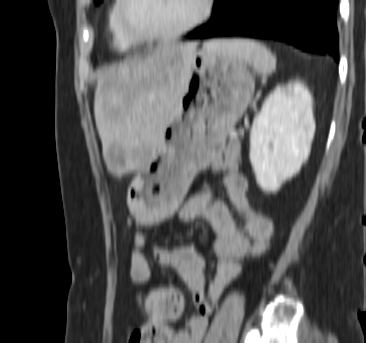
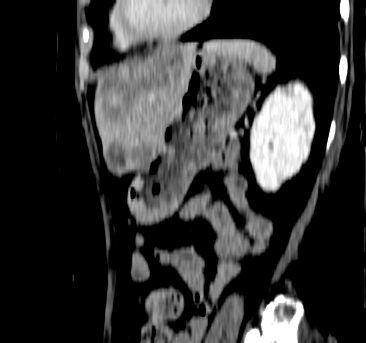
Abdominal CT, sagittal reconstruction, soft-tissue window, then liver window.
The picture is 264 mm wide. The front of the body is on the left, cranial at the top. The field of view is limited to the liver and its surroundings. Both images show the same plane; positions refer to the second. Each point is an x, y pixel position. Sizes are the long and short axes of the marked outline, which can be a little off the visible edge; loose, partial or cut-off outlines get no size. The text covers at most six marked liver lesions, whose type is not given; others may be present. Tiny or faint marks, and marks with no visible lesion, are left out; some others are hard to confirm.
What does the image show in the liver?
Two focal liver lesions are marked on this plane. (1) Large lobulated hypoattenuating lesion in the left hepatic lobe, at (159, 67). (2) Hypoattenuating mass lesion in the left lobe, 33 by 20 mm overall, at (118, 156).
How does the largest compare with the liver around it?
Lesion 1 is hypoattenuating to the liver parenchyma by about 20 HU (80 versus 100 HU). It may consist of adjoining lesions.